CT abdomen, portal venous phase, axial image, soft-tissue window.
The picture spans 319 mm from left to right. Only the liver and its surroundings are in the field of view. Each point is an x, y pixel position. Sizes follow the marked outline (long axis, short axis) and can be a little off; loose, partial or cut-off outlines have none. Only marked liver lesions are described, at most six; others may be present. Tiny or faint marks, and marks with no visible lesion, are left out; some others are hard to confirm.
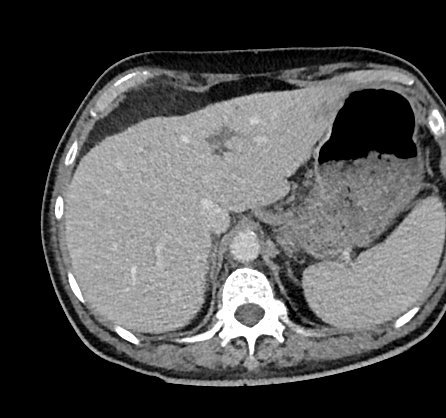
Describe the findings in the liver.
Oval hypoattenuating focal lesion in the left hepatic lobe, about 15 x 12 mm.
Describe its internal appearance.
Its attenuation is about 65 HU; the adjacent liver is about 95 HU.
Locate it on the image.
It lies at (324, 112).